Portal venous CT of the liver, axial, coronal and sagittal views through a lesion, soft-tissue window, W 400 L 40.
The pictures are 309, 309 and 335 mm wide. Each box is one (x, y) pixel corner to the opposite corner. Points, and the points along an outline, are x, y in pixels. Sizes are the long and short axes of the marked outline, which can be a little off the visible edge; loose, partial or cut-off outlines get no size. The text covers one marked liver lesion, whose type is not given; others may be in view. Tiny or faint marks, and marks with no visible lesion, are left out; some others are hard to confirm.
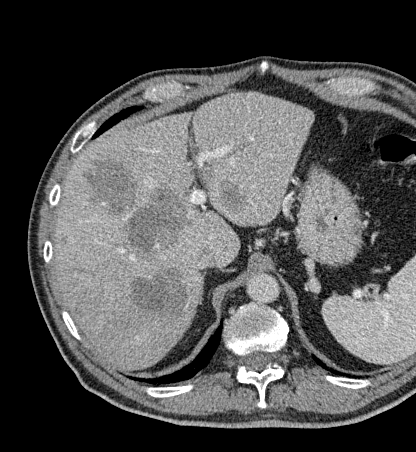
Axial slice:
There is a hypoattenuating lesion in the left liver lobe, measuring about 2.5 x 1.9 cm. It is hypoattenuating to the liver parenchyma by about 35 HU (60 versus 95 HU). Outline: 224,182 229,182 236,185 245,195 246,204 239,212 229,212 221,205 220,189 221,185.
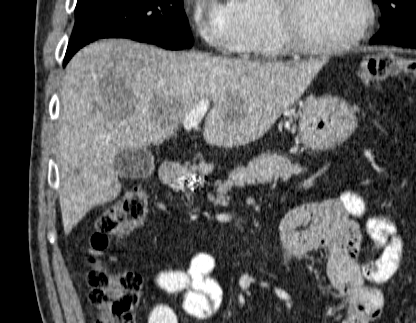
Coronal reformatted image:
2.5 x 2.1 cm. Outline: 230,95 237,95 244,101 246,105 245,118 243,122 238,126 226,126 221,118 220,105.
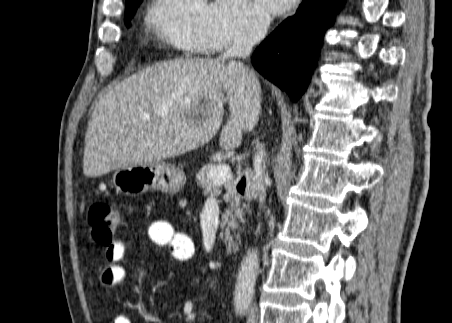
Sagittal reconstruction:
2.6 x 2.0 cm. Its edge follows 197,95 206,95 209,99 213,101 214,108 212,116 210,120 202,126 189,126 184,118 184,111 186,107 190,104 192,99.
IMPRESSION: The lesion has a longest axial diameter of 25 mm over all slices, spans 24 mm from top to bottom and holds about 5.9 mL.